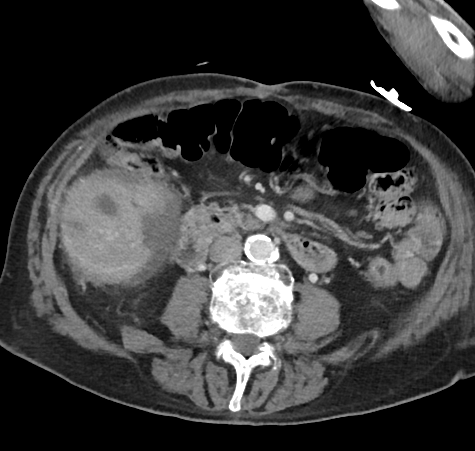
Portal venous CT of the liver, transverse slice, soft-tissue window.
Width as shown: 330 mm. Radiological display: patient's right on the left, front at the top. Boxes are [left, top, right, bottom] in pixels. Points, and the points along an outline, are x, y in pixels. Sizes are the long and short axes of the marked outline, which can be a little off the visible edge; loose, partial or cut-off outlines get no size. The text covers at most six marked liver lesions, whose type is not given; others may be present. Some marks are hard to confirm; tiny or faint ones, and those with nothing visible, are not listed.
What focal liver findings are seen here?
There is a round mass in the right hepatic lobe, measuring about 77 x 67 mm.
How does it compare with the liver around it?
It enhances only in part, measuring from about 25 to 100 HU.
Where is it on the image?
Its outline runs through 102,177 129,177 142,181 157,190 164,197 169,206 171,214 170,230 163,243 157,248 145,252 139,262 133,267 120,272 103,271 84,262 70,246 62,225 62,209 69,194 81,184.